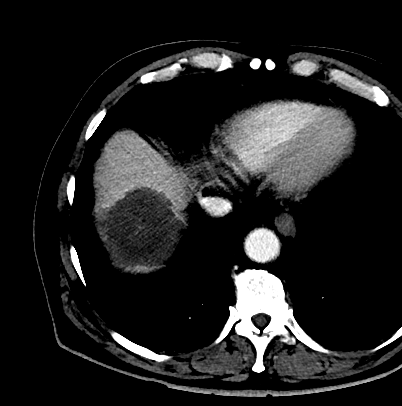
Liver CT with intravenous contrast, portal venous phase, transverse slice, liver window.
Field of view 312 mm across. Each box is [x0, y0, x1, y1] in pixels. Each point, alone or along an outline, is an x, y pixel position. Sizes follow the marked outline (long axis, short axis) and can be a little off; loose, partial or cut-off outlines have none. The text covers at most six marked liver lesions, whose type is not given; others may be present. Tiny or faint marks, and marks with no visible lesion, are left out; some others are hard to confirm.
FINDINGS: There is a large hypoattenuating mass in the right liver lobe. Its attenuation is about 25 HU; the adjacent liver is about 90 HU. It lies at (143, 224).
Impression: Large hypoattenuating mass in the right liver lobe.